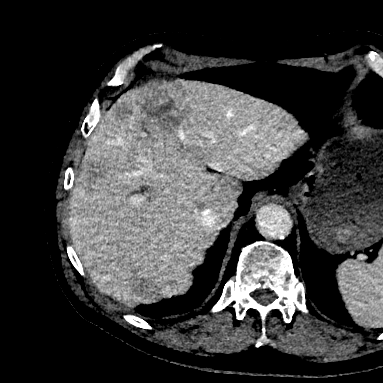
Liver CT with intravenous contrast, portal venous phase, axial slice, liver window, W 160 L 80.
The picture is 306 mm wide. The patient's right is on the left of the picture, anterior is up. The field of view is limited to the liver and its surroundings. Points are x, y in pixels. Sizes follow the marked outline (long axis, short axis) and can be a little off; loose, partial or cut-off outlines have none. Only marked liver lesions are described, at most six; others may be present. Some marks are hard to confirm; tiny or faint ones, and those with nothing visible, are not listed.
- Findings: At least three marked liver lesions are seen on this slice. (1) Hypoattenuating lesion in the liver, at (159, 115). (2) Hypoattenuating lesion in the right hepatic lobe, at (95, 172). (3) 14 x 14 mm rounded hypoattenuating lesion in the right liver lobe, anteriorly, at (122, 111).
- Appearance: Lesion 1 is hypoattenuating to the liver parenchyma by about 20 HU (70 versus 90 HU).
- Impression: Multiple liver lesions. All are hypoattenuating to the liver.